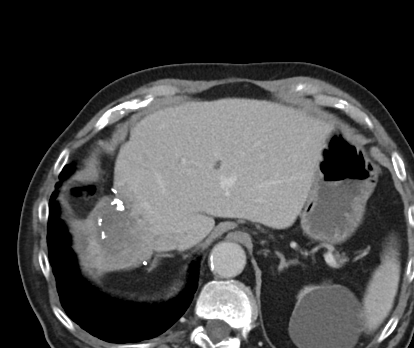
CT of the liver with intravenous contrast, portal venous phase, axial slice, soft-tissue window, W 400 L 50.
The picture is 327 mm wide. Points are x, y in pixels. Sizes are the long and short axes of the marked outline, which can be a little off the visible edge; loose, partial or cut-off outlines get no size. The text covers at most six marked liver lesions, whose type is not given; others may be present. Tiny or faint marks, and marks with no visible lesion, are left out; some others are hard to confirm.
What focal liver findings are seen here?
Two marked liver lesions are seen on this slice. (1) Heterogeneous mass lesion in the liver, subcapsular, at (117, 233). (2) 0.7 x 0.5 cm hypoattenuating lesion in the liver, at (217, 164). Lesion 2 is too small to characterize.
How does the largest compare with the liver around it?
Lesion 1's attenuation is heterogeneous, from about 30 to 190 HU. It contains markedly hyperattenuating material (over 1000 HU).